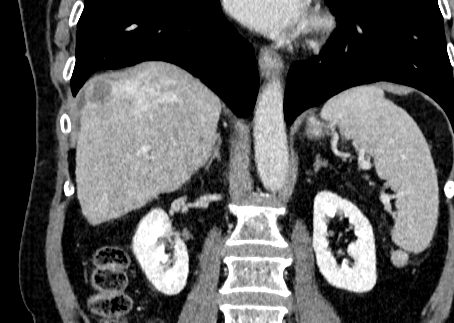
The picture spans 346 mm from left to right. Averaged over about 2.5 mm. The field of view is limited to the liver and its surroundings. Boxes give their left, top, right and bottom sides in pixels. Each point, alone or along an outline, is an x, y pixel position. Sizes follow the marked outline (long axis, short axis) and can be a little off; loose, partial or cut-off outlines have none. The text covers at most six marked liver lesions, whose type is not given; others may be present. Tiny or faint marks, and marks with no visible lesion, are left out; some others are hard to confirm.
Portal venous liver CT, coronal reformat, abdominal window (level 50, width 350 HU).
On this image: This plane shows a rounded poorly enhancing, hypoattenuating lesion in the right liver lobe, about 21 by 20 mm. It is hypoattenuating to the liver parenchyma by about 45 HU (60 versus 105 HU). Its edge follows (95, 79) (104, 79) (108, 81) (111, 85) (111, 96) (104, 104) (92, 103) (87, 97) (88, 85).
Impression: Rounded poorly enhancing, hypoattenuating lesion in the right liver lobe, 2.1 cm on this plane.